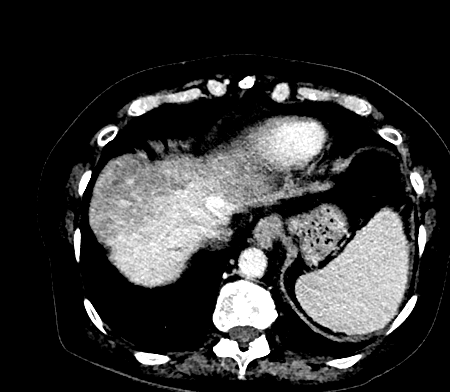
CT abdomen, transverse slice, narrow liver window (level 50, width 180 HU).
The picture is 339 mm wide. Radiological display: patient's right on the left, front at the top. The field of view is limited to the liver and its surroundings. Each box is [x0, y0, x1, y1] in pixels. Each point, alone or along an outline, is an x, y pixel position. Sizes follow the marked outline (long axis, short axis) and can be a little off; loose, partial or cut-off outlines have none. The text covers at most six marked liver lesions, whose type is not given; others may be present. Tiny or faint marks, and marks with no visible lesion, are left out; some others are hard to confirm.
This slice shows a large mildly hypoattenuating mass mostly in the right hepatic lobe. It measures about 60 HU against about 75 HU in the liver around it. It could be a cluster of lesions or two adjacent lesions that have merged. Position: (123, 179).